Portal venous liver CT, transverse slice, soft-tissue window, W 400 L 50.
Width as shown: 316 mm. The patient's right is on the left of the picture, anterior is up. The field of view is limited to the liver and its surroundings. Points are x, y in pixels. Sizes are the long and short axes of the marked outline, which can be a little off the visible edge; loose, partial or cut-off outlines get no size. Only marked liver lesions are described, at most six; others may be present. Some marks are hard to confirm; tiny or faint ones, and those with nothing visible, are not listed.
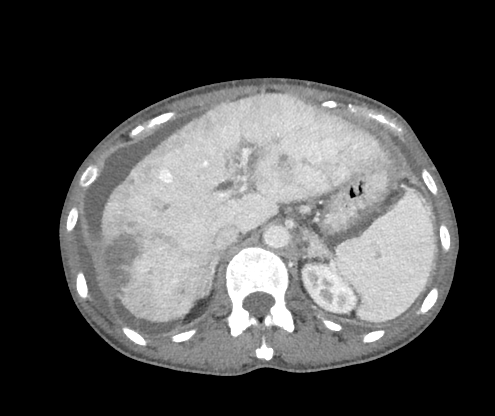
Two focal liver lesions are marked on this slice. (1) Lobulated hypoattenuating mass, in the right liver lobe, at (125, 248). (2) Hypoattenuating lesion in the liver, at (285, 166). Lesion 1's attenuation is about 60 HU; the adjacent liver is about 145 HU. It could be a cluster of lesions or two adjacent lesions that have merged.